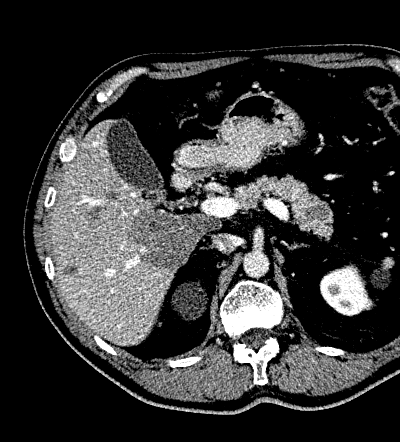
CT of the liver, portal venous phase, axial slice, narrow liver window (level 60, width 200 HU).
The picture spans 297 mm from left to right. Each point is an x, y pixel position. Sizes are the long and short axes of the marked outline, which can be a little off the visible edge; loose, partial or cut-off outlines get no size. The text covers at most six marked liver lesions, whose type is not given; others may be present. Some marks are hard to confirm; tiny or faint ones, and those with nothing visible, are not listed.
Three marked liver lesions are seen on this slice. (1) Poorly enhancing, hypoattenuating mass mostly in the right hepatic lobe, subcapsular, at (167, 241). (2) Ovoid poorly enhancing, hypoattenuating lesion, in the right liver lobe, at (94, 214). It is larger on the slices below. (3) Oval hypoattenuating lesion, 10 by 7 mm, in the right liver lobe, at (71, 270). Lesion 1 measures about 50 HU against about 85 HU in the liver around it.